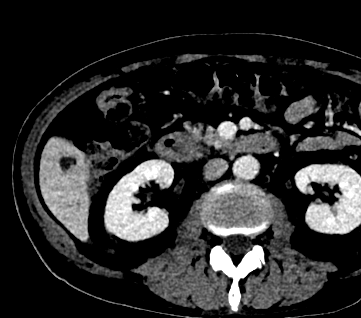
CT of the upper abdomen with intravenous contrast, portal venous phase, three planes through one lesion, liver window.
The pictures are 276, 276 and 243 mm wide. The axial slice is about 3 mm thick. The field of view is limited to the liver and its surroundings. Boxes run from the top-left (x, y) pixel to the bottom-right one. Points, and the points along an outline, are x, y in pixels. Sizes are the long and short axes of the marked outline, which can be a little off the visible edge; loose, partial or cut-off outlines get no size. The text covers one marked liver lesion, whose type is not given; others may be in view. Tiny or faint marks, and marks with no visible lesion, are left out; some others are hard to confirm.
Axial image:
This slice shows a hypoattenuating lesion in the right liver lobe, about 1.5 x 1.2 cm. It is hypoattenuating to the liver parenchyma by about 80 HU (20 versus 100 HU). It is well defined. Its bounding box is (59, 156) to (76, 172).
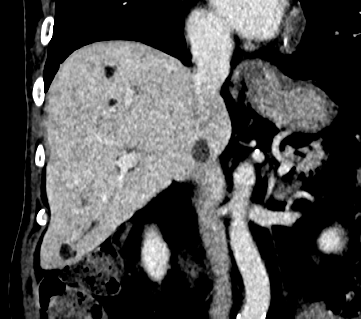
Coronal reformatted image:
1.4 x 1.2 cm. Location on the image: (59, 244) to (76, 260).
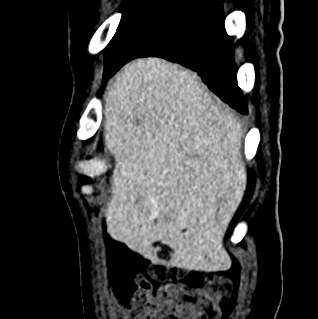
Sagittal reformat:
1.9 x 1.3 cm. It lies within (152, 242) to (172, 260).
Conclusion: The lesion is 1.4 x 1.8 x 1.5 cm in extent (transverse x anteroposterior x craniocaudal), about 1.4 mL.